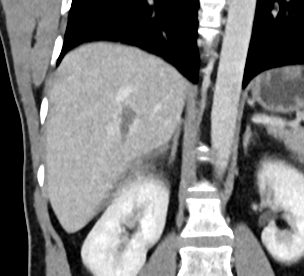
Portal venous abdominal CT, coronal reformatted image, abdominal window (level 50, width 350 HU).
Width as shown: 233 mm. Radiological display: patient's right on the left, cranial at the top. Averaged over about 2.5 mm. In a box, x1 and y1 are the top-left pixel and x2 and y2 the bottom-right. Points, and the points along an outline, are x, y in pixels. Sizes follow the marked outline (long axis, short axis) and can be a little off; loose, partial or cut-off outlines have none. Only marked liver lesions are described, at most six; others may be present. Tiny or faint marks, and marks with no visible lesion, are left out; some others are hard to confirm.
A poorly enhancing, hypoattenuating focal lesion is seen in the right liver lobe; it measures about 23 x 12 mm on this plane. Its attenuation is about 55 HU; the adjacent liver is about 120 HU. Its margin is well defined. It lies within x1=119 y1=107 x2=135 y2=136.